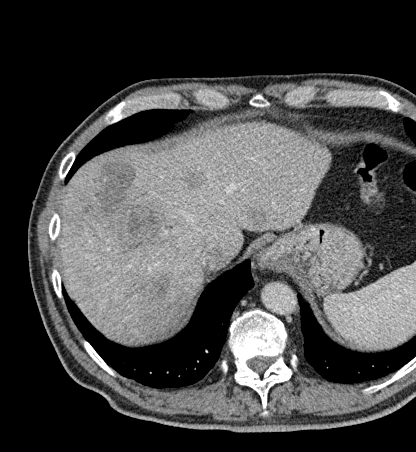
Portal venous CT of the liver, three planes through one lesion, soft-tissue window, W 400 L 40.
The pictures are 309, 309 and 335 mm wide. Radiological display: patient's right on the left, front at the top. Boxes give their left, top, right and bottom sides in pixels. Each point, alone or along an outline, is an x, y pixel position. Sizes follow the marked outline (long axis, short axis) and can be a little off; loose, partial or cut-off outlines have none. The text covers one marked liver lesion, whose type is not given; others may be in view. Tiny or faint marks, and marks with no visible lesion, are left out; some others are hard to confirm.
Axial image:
A hypoattenuating focal lesion is seen in the left lobe; it measures about 1.5 x 1.2 cm on this slice. It is hypoattenuating to the liver parenchyma by about 30 HU (65 versus 95 HU). Its bounding box is left=249, top=209, right=266, bottom=227.
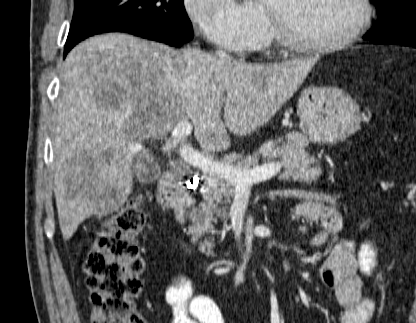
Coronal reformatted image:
1.6 x 1.2 cm. Its bounding box is left=249, top=71, right=266, bottom=90.
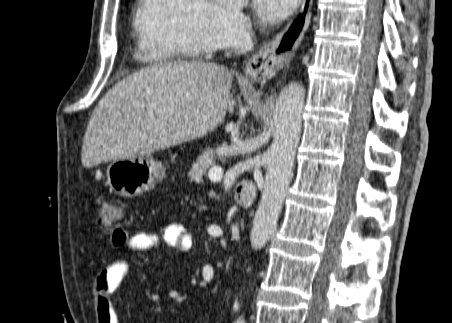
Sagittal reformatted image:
1.6 x 1.4 cm. Its bounding box is left=210, top=71, right=227, bottom=90.
IMPRESSION: The lesion is 1.3 x 1.4 x 1.5 cm in extent (transverse x anteroposterior x craniocaudal), about 1.4 mL.